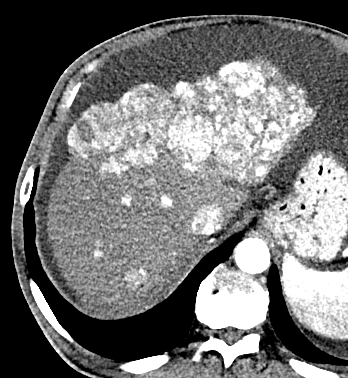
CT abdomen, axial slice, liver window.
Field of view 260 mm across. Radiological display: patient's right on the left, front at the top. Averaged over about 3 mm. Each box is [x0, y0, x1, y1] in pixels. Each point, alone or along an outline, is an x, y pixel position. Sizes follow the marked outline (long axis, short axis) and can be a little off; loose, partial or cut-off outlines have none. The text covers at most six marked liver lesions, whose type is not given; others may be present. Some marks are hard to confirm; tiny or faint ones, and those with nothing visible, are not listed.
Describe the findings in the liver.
Five focal liver lesions are marked on this slice. (1) Hyperattenuating lesion, 18.8 x 9.3 cm overall, in the liver, outline 250,60 275,63 307,92 314,110 312,122 255,185 209,170 187,170 169,156 158,157 132,172 103,177 95,171 93,162 76,158 66,147 70,128 94,105 116,105 142,86 172,88 179,82 198,83 230,62. (2) Hyperattenuating lesion, 2.0 x 1.6 cm, in the right hepatic lobe, posteriorly, outline 130,272 140,272 147,278 149,282 149,289 146,293 135,294 127,288 127,276. (3) Hyperattenuating focal lesion, 1.0 x 0.9 cm, in the right hepatic lobe, outline 96,248 102,248 105,251 105,255 103,258 97,259 94,256 94,250. (4) 1.0 x 0.9 cm round hyperattenuating lesion in the right lobe, outline 122,197 128,197 131,200 131,204 129,207 123,208 120,205 120,199. (5) 1.0 x 0.9 cm hyperattenuating focal lesion in the liver, outline 163,197 169,197 172,200 172,204 170,207 164,208 161,205 161,199.
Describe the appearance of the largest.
Lesion 1 is hyperattenuating to the liver parenchyma by about 55 HU (80 versus 25 HU). Its attenuation is heterogeneous. It may consist of adjoining lesions.